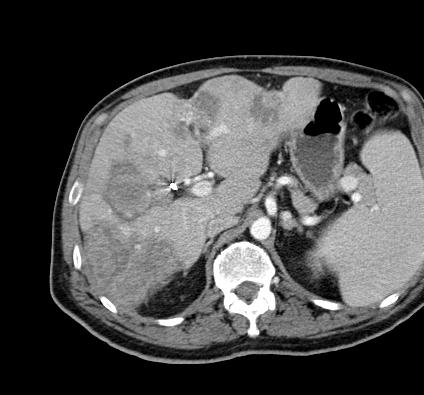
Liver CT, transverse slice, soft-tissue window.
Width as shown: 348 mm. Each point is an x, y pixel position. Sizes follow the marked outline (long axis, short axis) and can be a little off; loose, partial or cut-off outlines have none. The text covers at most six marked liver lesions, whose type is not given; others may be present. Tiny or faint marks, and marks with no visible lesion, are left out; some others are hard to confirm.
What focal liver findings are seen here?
There are six marked areas on this slice; they are parts of four liver lesions. (1a) Large hypoattenuating part, in the right hepatic lobe, at (127, 266). (1b) Hypoattenuating part, 53 x 43 mm, in the right liver lobe, at (127, 190). (2) 32 x 23 mm hypoattenuating lesion mainly in the left lobe, at (205, 106). (1c) 28 x 25 mm round hypoattenuating part in the left hepatic lobe, at (264, 110). (3) 12 x 9 mm hypoattenuating lesion in the liver, at (180, 131). (4) Hypoattenuating focal lesion, 11 x 9 mm, in the right lobe, anteriorly, at (126, 140).
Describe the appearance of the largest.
Part 1a's attenuation is about 65 HU; the adjacent liver is about 105 HU.